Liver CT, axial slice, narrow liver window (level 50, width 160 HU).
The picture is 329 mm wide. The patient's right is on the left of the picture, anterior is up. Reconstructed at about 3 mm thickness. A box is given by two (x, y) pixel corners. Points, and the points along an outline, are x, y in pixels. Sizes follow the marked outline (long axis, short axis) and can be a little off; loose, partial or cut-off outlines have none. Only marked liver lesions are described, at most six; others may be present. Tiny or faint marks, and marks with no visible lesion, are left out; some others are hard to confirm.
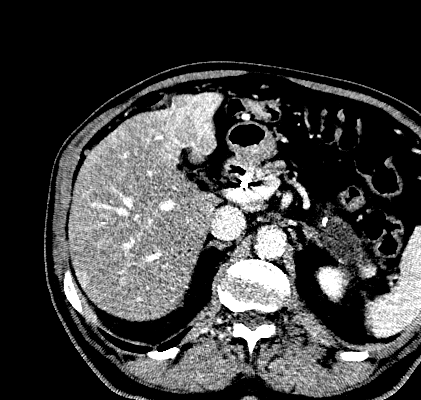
FINDINGS: This slice shows at least two marked areas that join into one lesion outside it. (1a) Round part in the liver, at (185, 131). This slice passes near its lower end. (1b) Part, in the liver, at (180, 104). It is larger on the slices above.